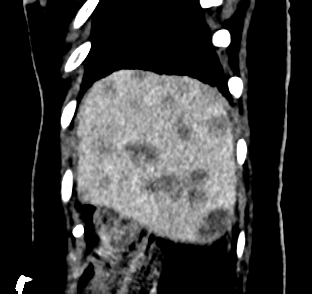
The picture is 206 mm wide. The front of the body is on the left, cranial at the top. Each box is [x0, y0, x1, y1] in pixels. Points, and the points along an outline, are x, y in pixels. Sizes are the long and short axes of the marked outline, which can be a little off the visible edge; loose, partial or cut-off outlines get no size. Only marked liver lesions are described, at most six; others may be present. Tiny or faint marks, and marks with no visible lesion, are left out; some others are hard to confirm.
CT of the liver with intravenous contrast, portal venous phase, sagittal reformat, liver window.
On this image: This plane shows at least seven marked areas, which belong to at least six liver lesions. (1a) Large hypoattenuating part in the right lobe, at (163, 181). (1b) Ovoid poorly enhancing, hypoattenuating part, 28 x 17 mm, in the right lobe, posteriorly, subcapsular, within [197, 208, 231, 241]. (2) Hypoattenuating focal lesion, in the right liver lobe, toward the back, at (219, 124). Only its margin lies in this plane. (3) Poorly enhancing, hypoattenuating focal lesion, 15 x 10 mm, in the right hepatic lobe, within [176, 120, 190, 140]. (4) Hypoattenuating lesion in the right liver lobe, toward the front, at (102, 148). (5) Hypoattenuating focal lesion, 8 mm, in the right liver lobe, anteriorly, within [103, 83, 113, 91]. Lesion 5 is too small to characterize. Part 1a's attenuation is about 60 HU; the adjacent liver is about 100 HU. It enhances unevenly, from about 40 to 95 HU. Its outline is notched, as when neighboring lesions touch.
Conclusion: Multiple liver lesions in the right lobe. All are hypoattenuating to the liver.